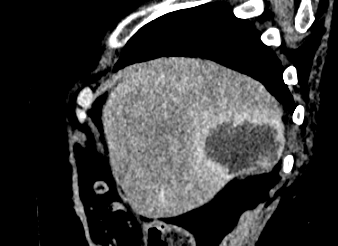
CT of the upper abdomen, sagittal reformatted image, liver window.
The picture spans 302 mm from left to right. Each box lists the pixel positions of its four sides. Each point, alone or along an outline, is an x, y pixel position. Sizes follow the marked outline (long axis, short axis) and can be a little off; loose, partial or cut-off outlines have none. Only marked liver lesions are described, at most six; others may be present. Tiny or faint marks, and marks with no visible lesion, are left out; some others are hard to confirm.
Findings: Ovoid hypoattenuating focal lesion in the right liver lobe, about 66 x 47 mm. It is hypoattenuating to the liver parenchyma by about 60 HU (20 versus 80 HU). It lies within left=206, top=121, right=279, bottom=173.
Summary: Ovoid hypoattenuating focal lesion, 6.6 cm, in the right liver lobe.